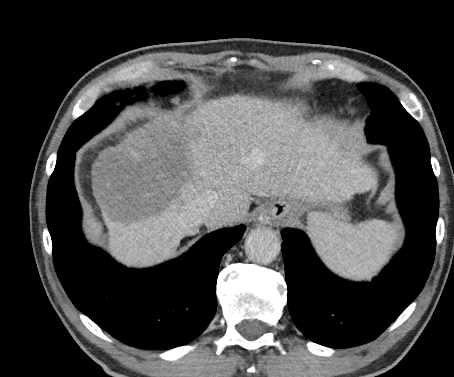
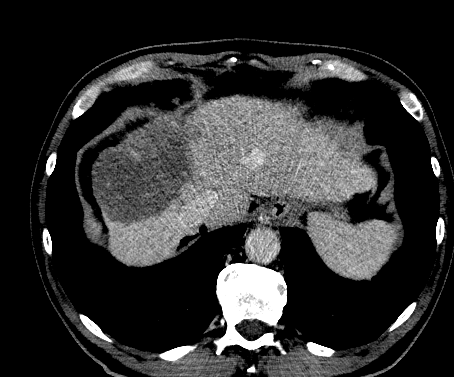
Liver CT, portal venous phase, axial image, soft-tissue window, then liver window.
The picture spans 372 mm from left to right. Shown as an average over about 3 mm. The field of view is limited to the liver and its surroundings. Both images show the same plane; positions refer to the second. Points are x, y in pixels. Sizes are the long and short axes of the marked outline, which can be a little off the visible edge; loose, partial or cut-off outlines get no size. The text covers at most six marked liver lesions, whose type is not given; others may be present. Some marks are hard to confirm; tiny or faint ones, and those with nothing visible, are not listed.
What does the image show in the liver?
This slice shows a hypoattenuating, poorly enhancing lesion mainly in the right lobe, abutting the liver capsule, about 10.5 x 6.7 cm.
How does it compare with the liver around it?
Its attenuation is about 55 HU; the adjacent liver is about 105 HU.